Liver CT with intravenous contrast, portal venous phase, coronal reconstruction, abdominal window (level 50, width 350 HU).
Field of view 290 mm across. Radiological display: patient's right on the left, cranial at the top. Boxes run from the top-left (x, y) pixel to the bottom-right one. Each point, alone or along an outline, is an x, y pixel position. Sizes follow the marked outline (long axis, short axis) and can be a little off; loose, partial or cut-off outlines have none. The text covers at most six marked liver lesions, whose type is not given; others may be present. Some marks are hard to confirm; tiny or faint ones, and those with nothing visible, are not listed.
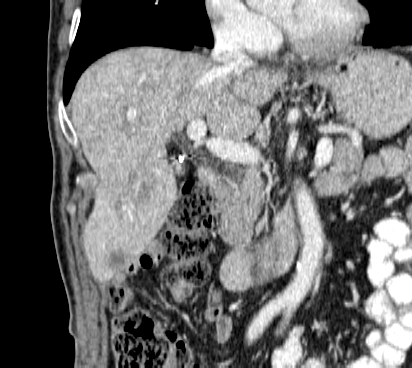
This plane shows three marked liver lesions. (1) Hypoattenuating focal lesion in the right liver lobe, at (140, 184). Only its margin lies in this plane. (2) Round poorly enhancing, hypoattenuating lesion, 16 by 13 mm, in the right liver lobe, outline 117,249 125,251 127,256 126,263 122,267 110,267 107,263 107,256 111,253 111,251 116,251. (3) Hypoattenuating lesion, in the right liver lobe, at (125, 126). Only its margin lies in this plane. Lesion 1 is hypoattenuating to the liver parenchyma by about 25 HU (95 versus 120 HU).